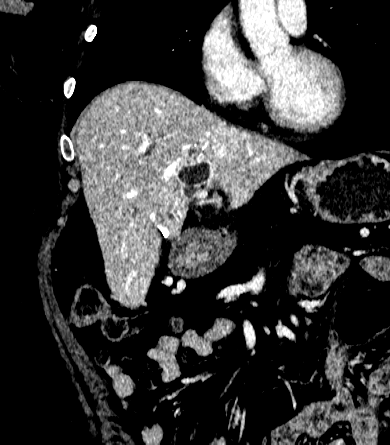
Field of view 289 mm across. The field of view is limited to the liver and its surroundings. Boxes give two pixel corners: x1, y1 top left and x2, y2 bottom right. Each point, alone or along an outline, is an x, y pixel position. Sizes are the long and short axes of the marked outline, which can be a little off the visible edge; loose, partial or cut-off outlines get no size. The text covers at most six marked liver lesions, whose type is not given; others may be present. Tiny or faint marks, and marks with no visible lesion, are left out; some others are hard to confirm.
Portal venous liver CT, coronal reformatted image, liver window.
This plane shows an ovoid hypoattenuating lesion in the liver, about 23 x 17 mm. It is hypoattenuating to the liver parenchyma by about 90 HU (25 versus 115 HU). It is well defined. Location on the image: x1=179 y1=163 x2=208 y2=188.